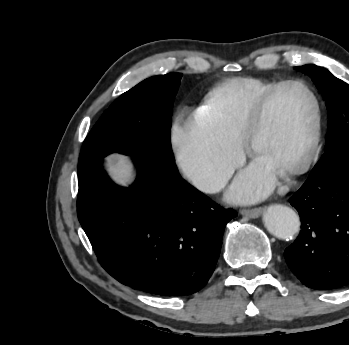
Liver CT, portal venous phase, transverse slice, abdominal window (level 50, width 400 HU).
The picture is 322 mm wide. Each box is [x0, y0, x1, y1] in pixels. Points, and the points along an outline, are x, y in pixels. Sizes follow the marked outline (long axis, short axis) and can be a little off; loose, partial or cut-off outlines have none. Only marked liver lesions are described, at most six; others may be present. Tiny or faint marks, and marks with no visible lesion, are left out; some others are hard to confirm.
This slice shows a hypoattenuating focal lesion in the right hepatic lobe. This slice passes near its upper end. Position: (114, 161).